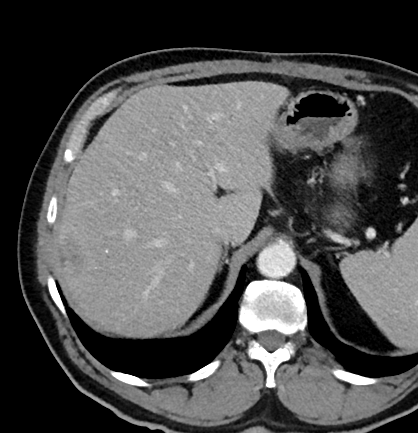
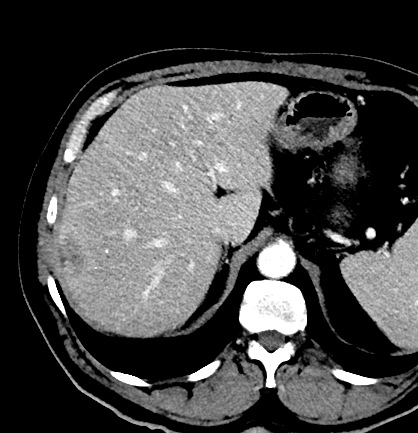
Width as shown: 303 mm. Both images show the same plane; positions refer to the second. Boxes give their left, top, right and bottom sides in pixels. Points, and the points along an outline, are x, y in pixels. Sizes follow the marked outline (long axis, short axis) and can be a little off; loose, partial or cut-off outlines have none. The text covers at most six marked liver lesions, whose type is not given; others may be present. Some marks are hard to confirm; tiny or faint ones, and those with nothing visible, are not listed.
CT abdomen, axial image, soft-tissue window, then liver window.
On this image: A hypoattenuating lesion is seen in the right liver lobe. This slice passes near its upper end. It is hypoattenuating to the liver parenchyma by about 20 HU (65 versus 85 HU). Location on the image: (71, 254).
IMPRESSION: Hypoattenuating lesion in the right liver lobe on this slice.